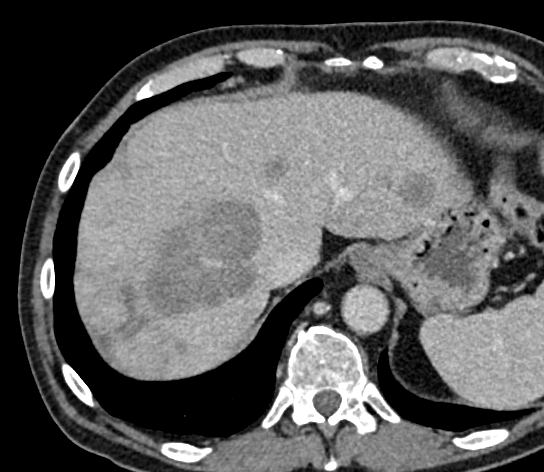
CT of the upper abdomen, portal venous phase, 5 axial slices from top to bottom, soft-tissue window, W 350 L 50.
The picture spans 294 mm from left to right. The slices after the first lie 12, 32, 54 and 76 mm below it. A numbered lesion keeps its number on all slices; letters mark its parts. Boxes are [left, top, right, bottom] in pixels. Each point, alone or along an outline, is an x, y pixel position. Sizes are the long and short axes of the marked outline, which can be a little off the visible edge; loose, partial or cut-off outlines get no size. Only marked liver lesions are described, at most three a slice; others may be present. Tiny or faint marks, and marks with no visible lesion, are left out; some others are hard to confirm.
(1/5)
There are at least five marked areas on this slice; they are parts of at least three liver lesions. (1a) 88 x 52 mm poorly enhancing, hypoattenuating part mostly in the right hepatic lobe, within [120, 199, 261, 317]. (2) 21 x 20 mm rounded poorly enhancing, hypoattenuating lesion in the left lobe, within [397, 172, 435, 208]. (3) 13 x 12 mm round hypoattenuating lesion in the left hepatic lobe, within [264, 158, 286, 179]. Part 1a measures about 60 HU against about 100 HU in the liver around it.
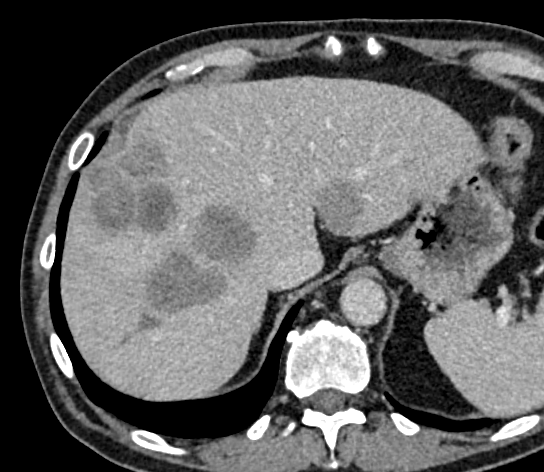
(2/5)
This slice shows three marked liver lesions. (4) Large hypoattenuating lesion, in the right hepatic lobe, at (125, 184). It is larger on the slices below. (1) Lobulated hypoattenuating, poorly enhancing lesion mostly in the right hepatic lobe, 71 x 36 mm overall, within [145, 205, 256, 313]. (5) 30 x 26 mm round hypoattenuating mass mostly in the left hepatic lobe, subcapsular, within [316, 180, 364, 233]. Lesion 4's attenuation is about 55 HU; the adjacent liver is about 100 HU. It enhances only in part, measuring from about 25 to 90 HU.
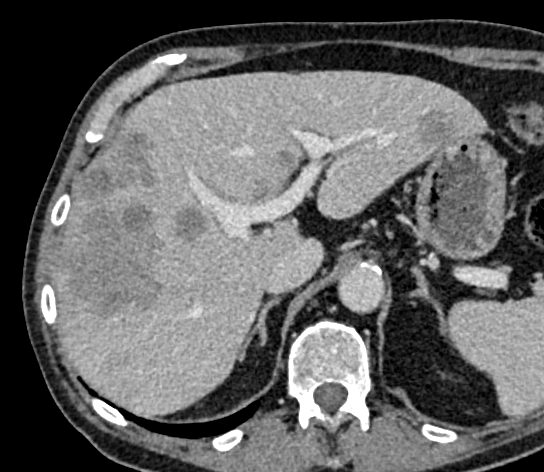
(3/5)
This slice shows five marked areas, which belong to four liver lesions. (4a) Lobulated hypoattenuating part in the right hepatic lobe, 103 x 58 mm overall, within [58, 131, 161, 315]. (6) 22 x 20 mm round hypoattenuating lesion in the left liver lobe, within [416, 111, 455, 144]. (4b) Rounded poorly enhancing, hypoattenuating part, 20 x 18 mm, in the right lobe, within [174, 206, 206, 241]. Part 4a's attenuation is about 65 HU; the adjacent liver is about 100 HU. It may consist of adjoining lesions.
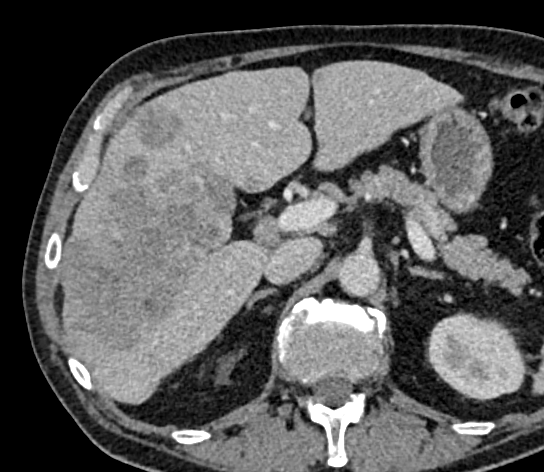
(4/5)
One marked liver lesion appears as at least two separate parts on this slice. (4a) 117 x 66 mm hypoattenuating part in the right lobe, within [61, 157, 233, 351]. (4b) 25 x 24 mm round hypoattenuating part mainly in the right lobe, within [137, 105, 181, 148]. Part 4a measures about 70 HU against about 100 HU in the liver around it.
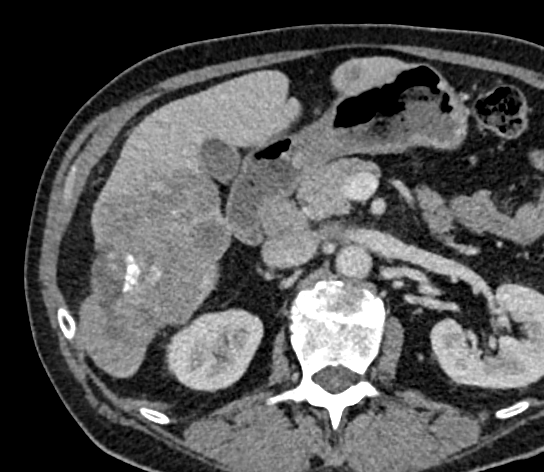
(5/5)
This slice shows two marked liver lesions. (4) 118 x 70 mm hypoattenuating lesion in the right liver lobe, within [81, 170, 228, 369]. (7) 9 mm hypoattenuating lesion in the left lobe, within [347, 64, 360, 80]. At this size, lesion 7 is too small to characterize. Lesion 4's attenuation is about 65 HU; the adjacent liver is about 100 HU. It is partially enhancing, ranging from about 30 to 95 HU.
Conclusion: More than 15 liver lesions are marked in the scan in both lobes. The largest is 10.9 x 14.4 x 10.1 cm in extent (transverse x anteroposterior x craniocaudal), about 380 mL.